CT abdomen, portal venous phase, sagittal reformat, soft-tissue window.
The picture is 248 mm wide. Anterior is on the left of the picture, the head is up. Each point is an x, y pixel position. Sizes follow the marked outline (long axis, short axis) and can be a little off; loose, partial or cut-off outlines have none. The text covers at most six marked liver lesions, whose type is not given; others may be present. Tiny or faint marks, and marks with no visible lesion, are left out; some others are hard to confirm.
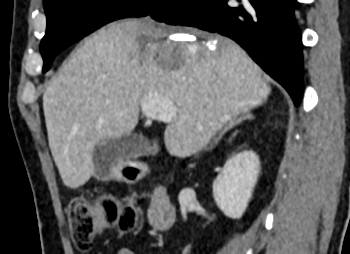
FINDINGS: One marked liver lesion appears as two separate parts on this plane. (1a) Large hypoattenuating part in the liver, subcapsular, at (149, 41). (1b) Hypoattenuating part in the liver, at (202, 55). Part 1a is hypoattenuating to the liver parenchyma by about 35 HU (65 versus 100 HU). It is heterogeneous, ranging from about 25 to 100 HU. It could be a cluster of lesions or two adjacent lesions that have merged. It contains markedly hyperattenuating material (over 1000 HU).